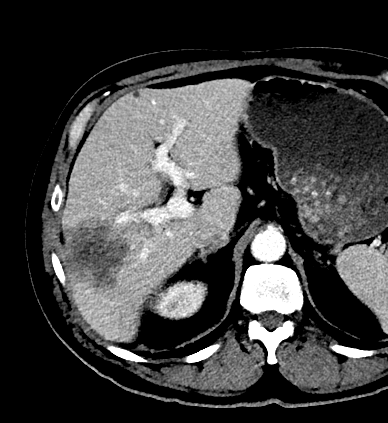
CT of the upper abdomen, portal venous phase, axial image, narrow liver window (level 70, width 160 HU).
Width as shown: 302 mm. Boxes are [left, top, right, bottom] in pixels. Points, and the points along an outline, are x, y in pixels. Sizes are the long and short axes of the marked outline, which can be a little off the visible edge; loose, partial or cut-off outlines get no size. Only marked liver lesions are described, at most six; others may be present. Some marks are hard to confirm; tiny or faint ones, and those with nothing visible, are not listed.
- Findings: This slice shows two marked liver lesions. (1) 5.6 x 5.3 cm poorly enhancing, hypoattenuating mass in the right hepatic lobe, outline 90,218 95,218 108,222 114,230 126,241 129,247 126,260 118,271 115,282 111,286 104,288 93,287 87,282 78,279 67,269 63,260 63,250 66,242 66,231 82,221. (2) 0.5 cm hypoattenuating lesion in the right liver lobe, toward the front, within [134, 92, 138, 96]. Lesion 2 is too small to characterize.
- Appearance: Lesion 1's attenuation is about 55 HU; the adjacent liver is about 95 HU.
- Impression: Multiple liver lesions in the right lobe, up to 5.6 cm here.